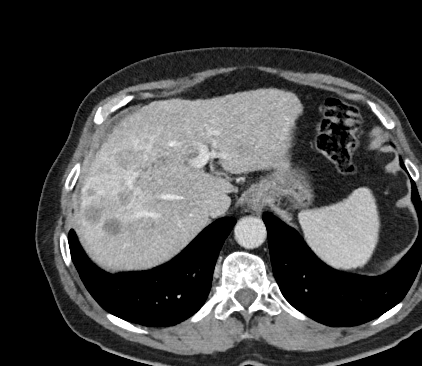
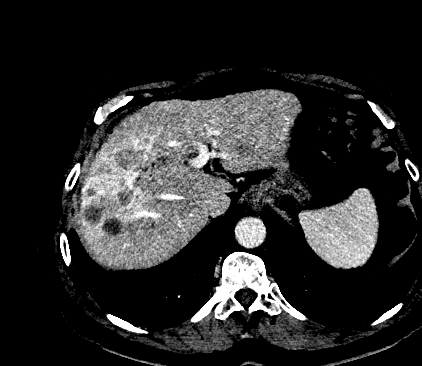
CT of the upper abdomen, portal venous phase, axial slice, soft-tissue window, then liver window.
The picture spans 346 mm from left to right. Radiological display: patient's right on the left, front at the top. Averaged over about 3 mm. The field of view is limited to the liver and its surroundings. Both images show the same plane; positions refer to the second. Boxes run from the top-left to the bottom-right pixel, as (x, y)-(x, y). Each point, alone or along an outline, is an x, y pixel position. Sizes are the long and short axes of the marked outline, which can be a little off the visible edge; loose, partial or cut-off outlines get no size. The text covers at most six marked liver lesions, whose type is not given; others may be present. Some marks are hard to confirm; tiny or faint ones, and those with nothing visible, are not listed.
On this image: This slice shows six marked areas, which belong to five liver lesions. (1) Hypoattenuating lesion, 2.0 x 1.6 cm, in the liver, within (115, 149)-(138, 168). (2a) Hypoattenuating, poorly enhancing part in the liver, at (112, 226). (2b) Round hypoattenuating part, 1.6 x 1.5 cm, in the liver, within (83, 205)-(101, 222). (3) Hypoattenuating lesion, 1.1 x 1.0 cm, in the liver, within (118, 192)-(129, 204). (4) Hypoattenuating lesion, 0.9 cm, in the liver, within (238, 145)-(248, 153). (5) Hypoattenuating lesion, 0.5 cm, in the liver, within (88, 190)-(93, 194). Lesions 4 and 5 are too small to characterize. Lesion 1 measures about 100 HU against about 125 HU in the liver around it.
Summary: Multiple liver lesions. All are hypoattenuating to the liver.